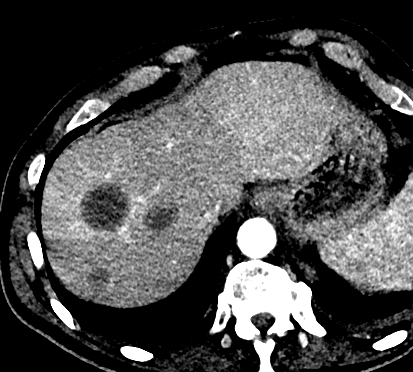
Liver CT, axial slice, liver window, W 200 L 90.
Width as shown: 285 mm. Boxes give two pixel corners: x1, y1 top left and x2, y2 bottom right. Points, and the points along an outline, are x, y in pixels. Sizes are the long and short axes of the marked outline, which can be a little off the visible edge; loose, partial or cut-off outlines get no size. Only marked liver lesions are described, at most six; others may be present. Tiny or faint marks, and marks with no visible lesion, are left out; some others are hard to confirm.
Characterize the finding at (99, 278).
Rounded hypoattenuating lesion in the right hepatic lobe, posteriorly, about 1.6 x 1.4 cm. Its attenuation is about 55 HU; the adjacent liver is about 90 HU.
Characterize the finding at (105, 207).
Rounded hypoattenuating mass in the right lobe, about 3.4 x 3.3 cm. It is hypoattenuating to the liver parenchyma by about 80 HU (40 versus 120 HU).
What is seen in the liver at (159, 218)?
Ovoid hypoattenuating lesion in the right liver lobe, about 2.5 x 1.8 cm. Its attenuation is about 45 HU; the adjacent liver is about 100 HU.